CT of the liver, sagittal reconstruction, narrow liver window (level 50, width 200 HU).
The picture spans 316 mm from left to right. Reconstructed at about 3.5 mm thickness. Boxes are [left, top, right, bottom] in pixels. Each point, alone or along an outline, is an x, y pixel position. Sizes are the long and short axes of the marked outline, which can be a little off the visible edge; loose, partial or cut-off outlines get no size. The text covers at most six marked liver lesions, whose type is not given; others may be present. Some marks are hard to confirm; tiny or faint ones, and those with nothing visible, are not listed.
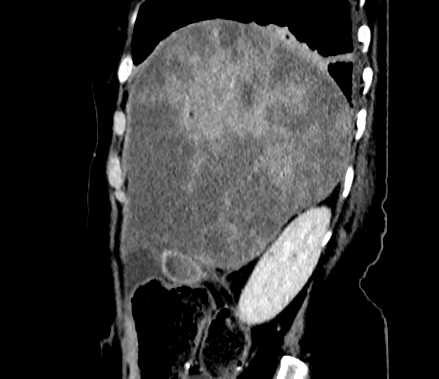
Description: One marked liver lesion appears as two separate parts on this plane. (1a) Large hypoattenuating part mainly in the right lobe, at (163, 158). (1b) Large lobulated hypoattenuating part in the right liver lobe, at (290, 81). Part 1a is hypoattenuating to the liver parenchyma by about 30 HU (30 versus 60 HU). Its outline is notched, as when neighboring lesions touch.